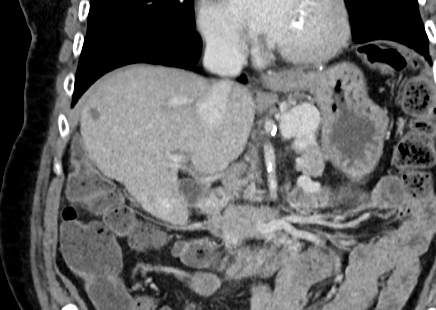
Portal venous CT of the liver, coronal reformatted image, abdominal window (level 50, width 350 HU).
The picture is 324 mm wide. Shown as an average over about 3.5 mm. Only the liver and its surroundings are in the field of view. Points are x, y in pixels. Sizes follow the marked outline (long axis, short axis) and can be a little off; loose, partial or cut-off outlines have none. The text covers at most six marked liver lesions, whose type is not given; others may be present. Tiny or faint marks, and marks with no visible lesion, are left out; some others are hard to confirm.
FINDINGS: This plane shows a round hypoattenuating lesion in the right lobe, about 10 by 9 mm. It is hypoattenuating to the liver parenchyma by about 55 HU (40 versus 95 HU). It is well defined. Location on the image: (94, 113).
Impression: Round hypoattenuating lesion in the right lobe, up to 1.0 cm here.